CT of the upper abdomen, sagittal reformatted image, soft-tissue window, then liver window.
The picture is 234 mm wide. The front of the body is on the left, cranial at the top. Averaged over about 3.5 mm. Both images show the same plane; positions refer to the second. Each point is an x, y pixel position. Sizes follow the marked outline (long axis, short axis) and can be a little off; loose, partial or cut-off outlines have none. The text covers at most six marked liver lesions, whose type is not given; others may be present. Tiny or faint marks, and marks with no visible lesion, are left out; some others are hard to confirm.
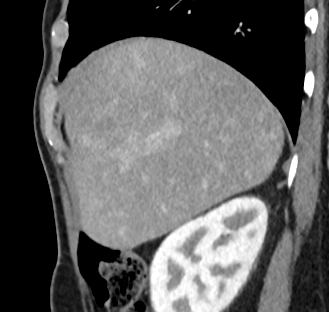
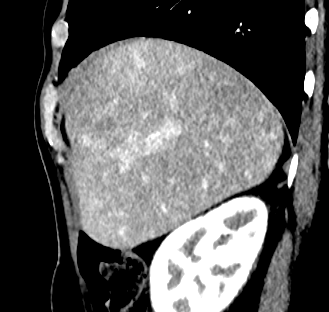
- Findings: There is a hypoattenuating lesion in the right liver lobe, anteriorly.
- Appearance: It measures about 80 HU against about 100 HU in the liver around it.
- Position: (104, 128).
- Impression: Hypoattenuating lesion in the right liver lobe on this plane.